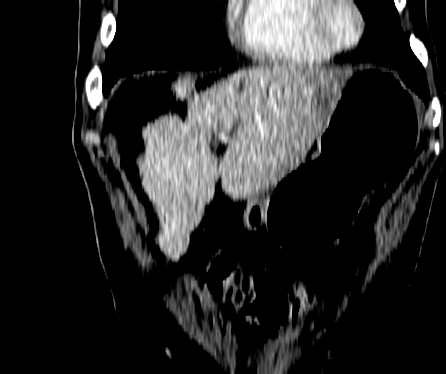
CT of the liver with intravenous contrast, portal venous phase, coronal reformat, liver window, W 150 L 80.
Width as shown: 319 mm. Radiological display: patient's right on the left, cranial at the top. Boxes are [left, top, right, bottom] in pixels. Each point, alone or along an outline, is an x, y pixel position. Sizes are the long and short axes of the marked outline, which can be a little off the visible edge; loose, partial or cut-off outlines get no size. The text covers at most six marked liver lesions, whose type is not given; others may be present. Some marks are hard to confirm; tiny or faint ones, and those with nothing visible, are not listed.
Findings: There is a hypoattenuating lesion in the left lobe. It measures about 60 HU against about 85 HU in the liver around it. Location on the image: (323, 100).
Conclusion: Hypoattenuating lesion in the left lobe.